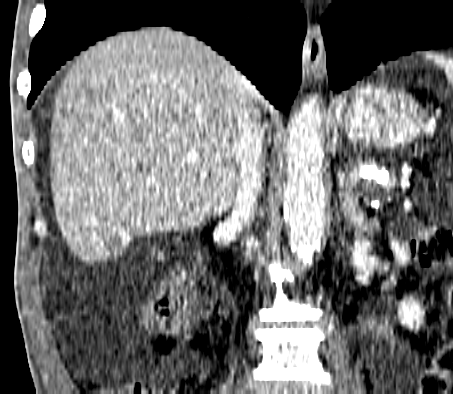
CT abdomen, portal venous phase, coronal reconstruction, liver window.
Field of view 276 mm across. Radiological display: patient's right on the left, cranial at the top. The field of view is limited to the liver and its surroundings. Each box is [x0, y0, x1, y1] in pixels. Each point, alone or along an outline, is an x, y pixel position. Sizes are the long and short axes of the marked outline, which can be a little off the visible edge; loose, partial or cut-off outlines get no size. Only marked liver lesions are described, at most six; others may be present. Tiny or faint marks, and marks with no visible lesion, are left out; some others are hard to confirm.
On this image: This plane shows a hypoattenuating focal lesion in the right lobe, about 1.3 x 1.1 cm. It is hypoattenuating to the liver parenchyma by about 25 HU (55 versus 80 HU). Its bounding box is [104, 236, 122, 255].
Impression: Hypoattenuating focal lesion, 1.3 cm, in the right lobe.